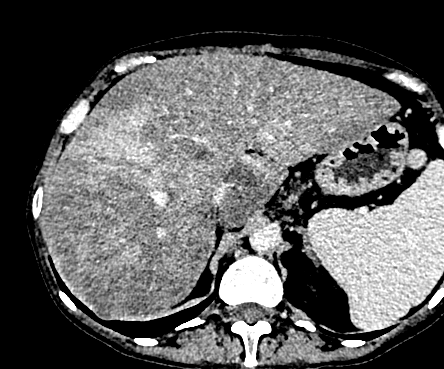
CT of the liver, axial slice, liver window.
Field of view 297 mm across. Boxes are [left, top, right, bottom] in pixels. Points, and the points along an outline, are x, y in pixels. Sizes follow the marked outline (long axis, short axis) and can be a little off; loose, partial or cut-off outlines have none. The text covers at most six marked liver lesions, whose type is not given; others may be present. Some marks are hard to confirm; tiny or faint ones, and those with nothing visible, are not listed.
There are at least four marked areas on this slice; they are parts of at least two liver lesions. (1a) Large faintly hypoattenuating part, in the right lobe, at (146, 299). (1b) Lobulated hypoattenuating part in the liver, 41 x 25 mm overall, within [215, 165, 262, 224]. (2a) Lobulated slightly hypoattenuating part in the liver, at (174, 150). (2b) Slightly hypoattenuating part in the liver, abutting the liver capsule, at (122, 98). Part 1a is hypoattenuating to the liver parenchyma by about 15 HU (35 versus 50 HU). It may consist of adjoining lesions.